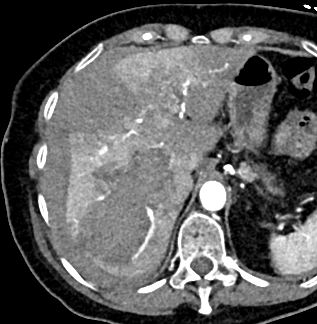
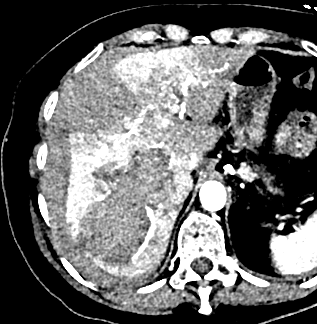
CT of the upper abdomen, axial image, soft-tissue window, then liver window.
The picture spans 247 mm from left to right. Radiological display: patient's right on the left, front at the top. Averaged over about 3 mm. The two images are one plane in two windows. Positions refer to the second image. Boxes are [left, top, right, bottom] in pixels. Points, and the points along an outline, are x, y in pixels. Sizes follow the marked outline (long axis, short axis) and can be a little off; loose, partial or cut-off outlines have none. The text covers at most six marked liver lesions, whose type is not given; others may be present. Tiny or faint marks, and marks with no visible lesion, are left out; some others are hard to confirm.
FINDINGS: Lesion mostly in the right hepatic lobe, about 9.9 x 5.4 cm overall. It may consist of adjoining lesions. Its edge follows 149,148 161,148 169,156 173,184 157,205 144,209 150,223 143,244 131,250 124,262 109,262 105,256 89,251 80,238 83,212 108,190 99,186 94,172 111,164 125,169 138,151.
Impression: Lesion mostly in the right hepatic lobe, 9.9 cm on this slice.